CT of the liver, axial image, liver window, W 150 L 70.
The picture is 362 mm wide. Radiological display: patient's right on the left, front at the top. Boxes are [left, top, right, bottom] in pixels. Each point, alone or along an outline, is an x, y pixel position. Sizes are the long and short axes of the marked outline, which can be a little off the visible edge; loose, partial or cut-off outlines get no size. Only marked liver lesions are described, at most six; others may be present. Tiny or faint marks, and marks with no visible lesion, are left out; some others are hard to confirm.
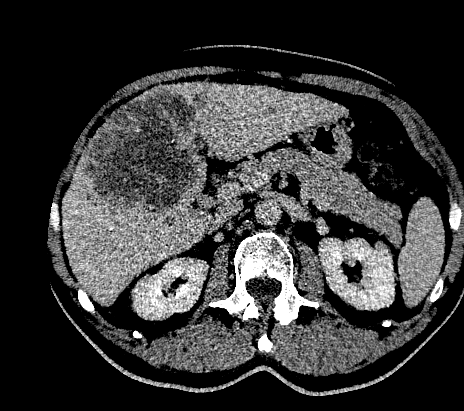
- Findings: This slice shows a hypoattenuating lesion mainly in the right lobe, about 112 by 82 mm.
- Appearance: It measures about 40 HU against about 75 HU in the liver around it.
- Position: Its bounding box is [84, 92, 203, 212].
- Impression: Hypoattenuating lesion mainly in the right lobe, up to 11.2 cm here.